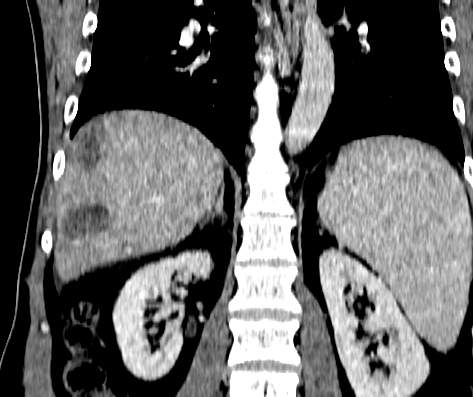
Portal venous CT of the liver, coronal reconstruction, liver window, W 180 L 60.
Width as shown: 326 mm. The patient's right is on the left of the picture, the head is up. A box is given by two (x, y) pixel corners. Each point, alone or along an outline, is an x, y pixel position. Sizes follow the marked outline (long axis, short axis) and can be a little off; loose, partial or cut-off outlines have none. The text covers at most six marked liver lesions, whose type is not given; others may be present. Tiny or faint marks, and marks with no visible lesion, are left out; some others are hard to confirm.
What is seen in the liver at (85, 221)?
Ovoid poorly enhancing, hypoattenuating lesion in the right hepatic lobe, about 34 x 25 mm. It is hypoattenuating to the liver parenchyma by about 40 HU (35 versus 75 HU).
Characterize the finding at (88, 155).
Poorly enhancing, hypoattenuating mass in the right hepatic lobe. Only its margin lies in this plane. Its attenuation is about 40 HU; the adjacent liver is about 75 HU.